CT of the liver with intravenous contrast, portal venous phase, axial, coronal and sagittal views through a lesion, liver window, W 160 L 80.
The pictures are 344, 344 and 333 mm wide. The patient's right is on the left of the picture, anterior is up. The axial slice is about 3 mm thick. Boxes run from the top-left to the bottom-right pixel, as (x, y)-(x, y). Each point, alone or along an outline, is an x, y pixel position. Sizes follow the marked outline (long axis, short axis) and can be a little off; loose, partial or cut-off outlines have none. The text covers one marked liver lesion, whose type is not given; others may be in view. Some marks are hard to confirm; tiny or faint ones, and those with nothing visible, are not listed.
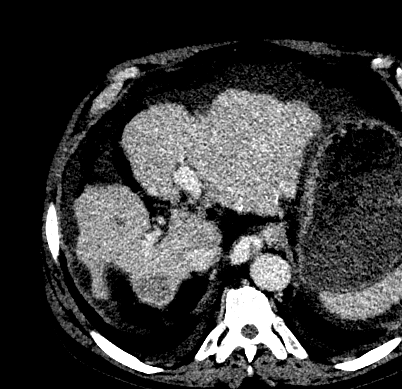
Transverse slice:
There is a hypoattenuating lesion in the liver, measuring about 30 x 20 mm. It measures about 75 HU against about 100 HU in the liver around it. Outline: (157, 273) (166, 275) (169, 278) (170, 292) (168, 294) (163, 296) (150, 295) (141, 292) (137, 288) (137, 281) (140, 278).
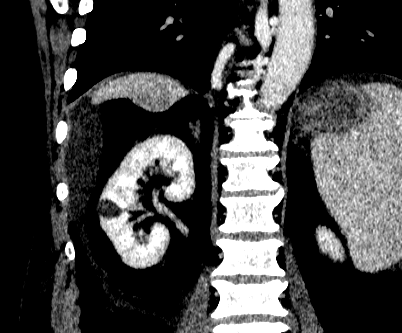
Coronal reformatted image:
29 x 23 mm. Its edge follows (157, 85) (167, 90) (170, 97) (170, 103) (165, 109) (156, 111) (150, 110) (143, 107) (137, 102) (137, 97) (142, 92) (149, 88) (156, 87).
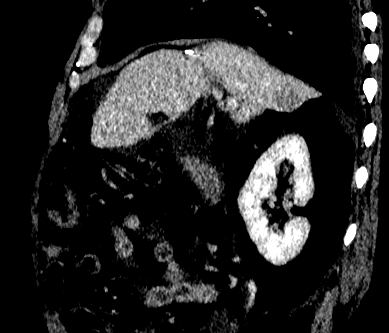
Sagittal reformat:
22 x 22 mm. Its outline runs through (286, 85) (287, 87) (289, 87) (294, 91) (296, 97) (295, 107) (291, 110) (280, 110) (276, 108) (273, 99) (275, 92) (285, 87).
Impression: The lesion is 2.9 x 2.1 x 2.3 cm in extent (transverse x anteroposterior x craniocaudal), about 6.7 mL.